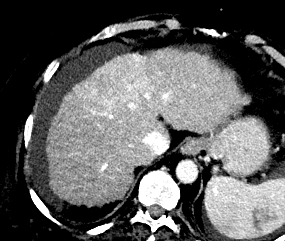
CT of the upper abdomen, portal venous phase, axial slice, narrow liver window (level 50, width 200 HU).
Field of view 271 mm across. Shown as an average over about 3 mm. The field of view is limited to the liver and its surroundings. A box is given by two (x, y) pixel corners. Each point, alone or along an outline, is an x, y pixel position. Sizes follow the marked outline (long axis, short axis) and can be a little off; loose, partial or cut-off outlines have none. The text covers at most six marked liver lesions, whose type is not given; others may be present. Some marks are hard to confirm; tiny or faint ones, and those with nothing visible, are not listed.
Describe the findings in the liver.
This slice shows a large faintly hyperattenuating mass in the liver.
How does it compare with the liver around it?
Its attenuation is about 100 HU; the adjacent liver is about 85 HU.
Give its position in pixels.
It lies at (125, 77).